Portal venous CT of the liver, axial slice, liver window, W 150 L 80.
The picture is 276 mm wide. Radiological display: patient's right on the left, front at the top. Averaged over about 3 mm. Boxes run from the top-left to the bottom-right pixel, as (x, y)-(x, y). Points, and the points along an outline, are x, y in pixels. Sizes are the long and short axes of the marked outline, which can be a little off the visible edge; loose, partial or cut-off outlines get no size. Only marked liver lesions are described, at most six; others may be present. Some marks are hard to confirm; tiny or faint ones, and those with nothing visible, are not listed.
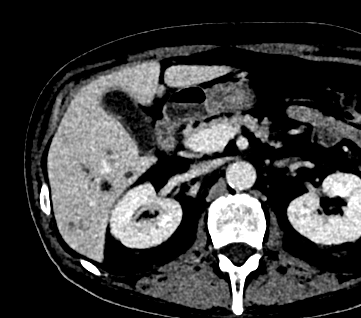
- Findings: This slice shows at least two marked liver lesions. (1) Round hypoattenuating lesion, 10 x 9 mm, in the right hepatic lobe, outline (103, 180) (106, 180) (111, 184) (110, 190) (105, 191) (101, 189) (100, 184). (2) Hypoattenuating lesion, 7 mm, in the right liver lobe, within (125, 171)-(132, 177). Lesion 2 is too small to characterize.
- Appearance: Lesion 1 measures about 20 HU against about 100 HU in the liver around it. Its margin is well defined.
- Impression: Multiple liver lesions in the right lobe, up to 1.0 cm here.